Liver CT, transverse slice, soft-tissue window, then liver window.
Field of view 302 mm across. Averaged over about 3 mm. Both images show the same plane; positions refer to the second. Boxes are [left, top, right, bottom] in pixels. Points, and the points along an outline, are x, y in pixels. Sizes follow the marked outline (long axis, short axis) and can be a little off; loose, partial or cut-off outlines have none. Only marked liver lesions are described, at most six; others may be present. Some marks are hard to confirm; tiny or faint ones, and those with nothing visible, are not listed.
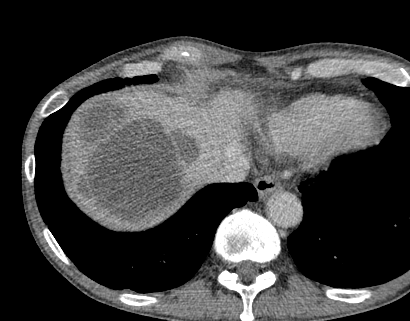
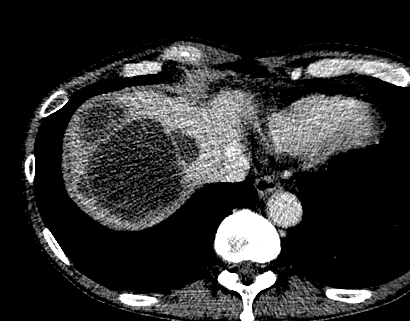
- Findings: A hypoattenuating mass is seen mostly in the right hepatic lobe; it measures about 100 x 81 mm on this slice.
- Appearance: Its attenuation is about 25 HU; the adjacent liver is about 80 HU.
- Position: It lies within [76, 98, 198, 223].
- Impression: Hypoattenuating mass mostly in the right hepatic lobe, up to 10.0 cm here.